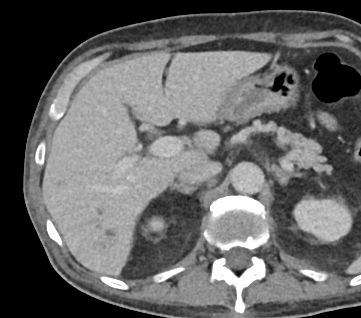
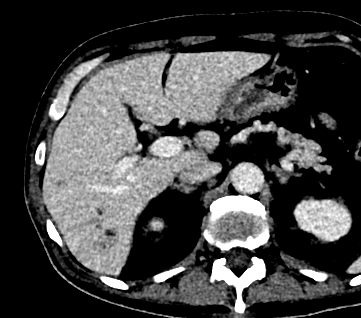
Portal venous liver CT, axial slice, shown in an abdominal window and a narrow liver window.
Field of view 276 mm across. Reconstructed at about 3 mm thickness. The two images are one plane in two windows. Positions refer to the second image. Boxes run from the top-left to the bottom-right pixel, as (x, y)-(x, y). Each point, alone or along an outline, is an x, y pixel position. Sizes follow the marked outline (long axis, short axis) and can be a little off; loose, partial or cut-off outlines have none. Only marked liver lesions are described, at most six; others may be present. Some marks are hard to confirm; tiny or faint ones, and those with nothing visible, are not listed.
FINDINGS: This slice shows two marked liver lesions. (1) Poorly enhancing, hypoattenuating focal lesion in the right hepatic lobe, toward the back, at (110, 234). (2) Hypoattenuating focal lesion, 0.4 cm, in the right liver lobe, toward the back, within (98, 210)-(101, 213). Lesion 2 is too small to characterize. Lesion 1's attenuation is about 45 HU; the adjacent liver is about 100 HU. It is well circumscribed.
IMPRESSION: Two liver lesions in the right lobe on this slice.